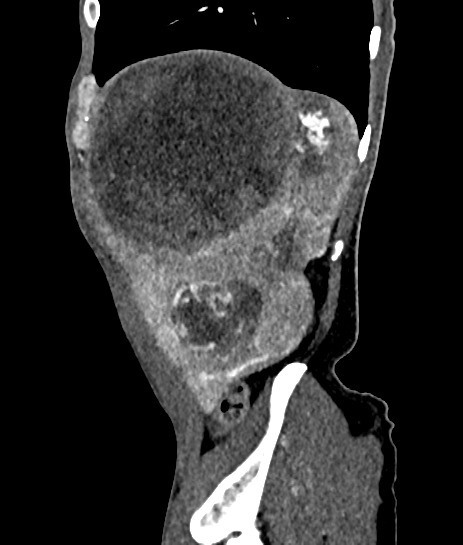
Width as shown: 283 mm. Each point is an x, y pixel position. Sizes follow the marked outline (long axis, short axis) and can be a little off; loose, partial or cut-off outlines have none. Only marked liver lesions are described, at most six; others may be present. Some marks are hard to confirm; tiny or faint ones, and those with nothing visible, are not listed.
CT of the upper abdomen, portal venous phase, sagittal reformat, liver window.
{"findings": "This plane shows at least three marked liver lesions. (1) Large hypoattenuating lesion in the right hepatic lobe, subcapsular, at (189, 148). (2) Large hypoattenuating mass, in the right hepatic lobe, at (219, 318). (3) Lobulated hypoattenuating mass, in the right liver lobe, at (289, 249).", "appearance": "Lesion 1 is hypoattenuating to the liver parenchyma by about 45 HU (45 versus 90 HU). It enhances only in part, measuring from about 20 to 75 HU. It could be a cluster of lesions or two adjacent lesions that have merged.", "impression": "Multiple liver lesions in the right lobe. All are hypoattenuating to the liver."}